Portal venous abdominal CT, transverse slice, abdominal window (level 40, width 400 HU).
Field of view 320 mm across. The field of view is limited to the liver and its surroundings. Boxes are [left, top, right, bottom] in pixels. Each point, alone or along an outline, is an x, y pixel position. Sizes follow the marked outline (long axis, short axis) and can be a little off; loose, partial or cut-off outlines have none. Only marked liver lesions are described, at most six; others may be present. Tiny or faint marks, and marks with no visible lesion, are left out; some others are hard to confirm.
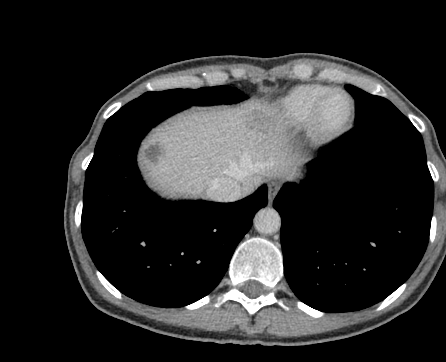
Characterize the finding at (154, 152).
Hypoattenuating lesion in the right liver lobe. This slice passes near its upper end. Its attenuation is about 25 HU; the adjacent liver is about 100 HU.
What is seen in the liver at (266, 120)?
Hypoattenuating focal lesion in the left lobe. It is hypoattenuating to the liver parenchyma by about 20 HU (75 versus 95 HU).